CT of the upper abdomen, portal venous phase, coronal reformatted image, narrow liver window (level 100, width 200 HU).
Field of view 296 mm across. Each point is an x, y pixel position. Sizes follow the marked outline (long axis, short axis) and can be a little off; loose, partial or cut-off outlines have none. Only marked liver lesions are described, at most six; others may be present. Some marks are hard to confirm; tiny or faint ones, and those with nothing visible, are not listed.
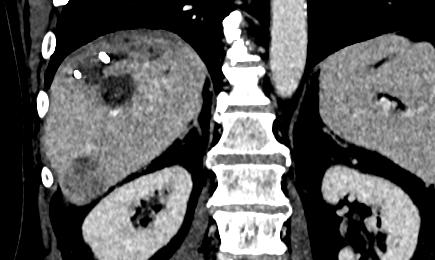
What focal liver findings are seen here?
Two focal liver lesions are marked on this plane. (1) Large hypoattenuating mass in the right lobe, subcapsular, at (116, 88). (2) Hypoattenuating lesion in the right hepatic lobe, at (84, 182). Only its margin lies in this plane.
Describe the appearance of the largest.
Lesion 1 measures about 55 HU against about 105 HU in the liver around it. Its attenuation is heterogeneous, from about 20 to 95 HU. It may consist of adjoining lesions. A markedly hyperattenuating focus of over 1000 HU lies within it.